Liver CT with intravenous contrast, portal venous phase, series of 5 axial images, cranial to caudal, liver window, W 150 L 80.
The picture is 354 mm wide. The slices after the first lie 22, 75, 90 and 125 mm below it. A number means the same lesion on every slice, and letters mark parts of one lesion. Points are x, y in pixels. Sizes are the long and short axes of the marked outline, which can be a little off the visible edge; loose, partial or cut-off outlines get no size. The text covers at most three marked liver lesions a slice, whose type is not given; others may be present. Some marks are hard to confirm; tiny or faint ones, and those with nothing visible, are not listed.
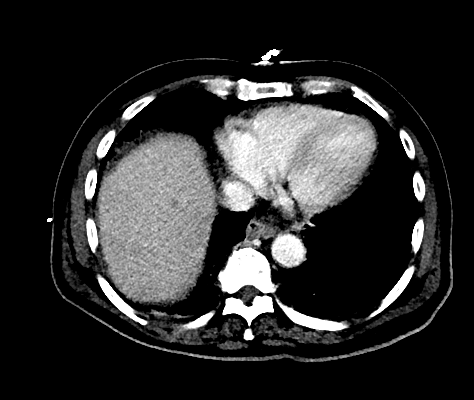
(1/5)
(1) Hypoattenuating focal lesion in the right liver lobe, about 4 mm. At this size it is too small to characterize. It lies at (174, 203).
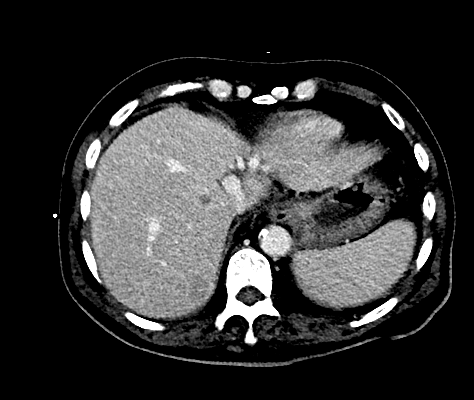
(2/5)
(2) This slice shows a hypoattenuating lesion in the liver, about 8 by 6 mm. It is too small to characterize. Location on the image: (204, 199).
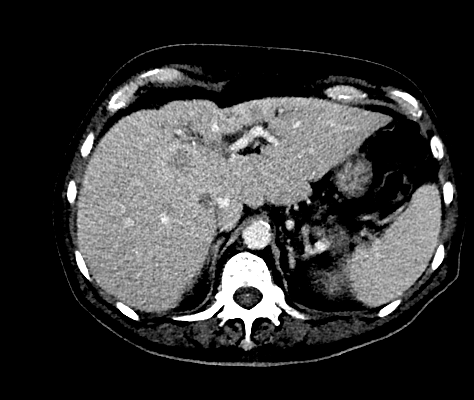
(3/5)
Two focal liver lesions are marked on this slice. (3) 19 by 18 mm rounded hypoattenuating lesion in the liver, at (180, 161). (4) 11 by 10 mm rounded hypoattenuating focal lesion in the liver, at (205, 199). Lesion 3's attenuation is about 85 HU; the adjacent liver is about 105 HU.
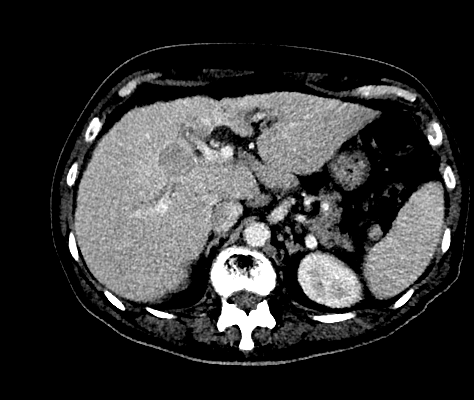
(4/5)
(3) A slightly hypoattenuating lesion is seen in the liver; it measures about 27 by 22 mm on this slice. Its attenuation is about 90 HU; the adjacent liver is about 100 HU.
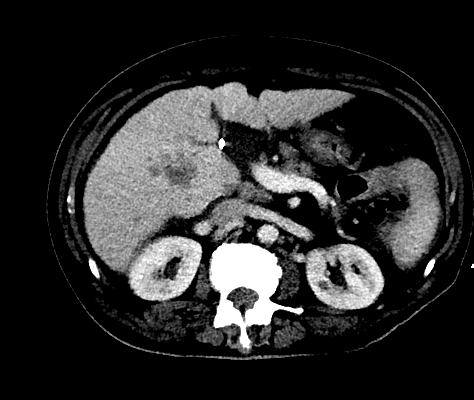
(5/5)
(5) There is a hypoattenuating mass lesion in the liver, measuring about 36 by 25 mm. It measures about 70 HU against about 100 HU in the liver around it.
IMPRESSION: These slices show five marked liver lesions. The largest is 3.6 x 2.6 x 3.0 cm in extent (transverse x anteroposterior x craniocaudal), about 12 mL.